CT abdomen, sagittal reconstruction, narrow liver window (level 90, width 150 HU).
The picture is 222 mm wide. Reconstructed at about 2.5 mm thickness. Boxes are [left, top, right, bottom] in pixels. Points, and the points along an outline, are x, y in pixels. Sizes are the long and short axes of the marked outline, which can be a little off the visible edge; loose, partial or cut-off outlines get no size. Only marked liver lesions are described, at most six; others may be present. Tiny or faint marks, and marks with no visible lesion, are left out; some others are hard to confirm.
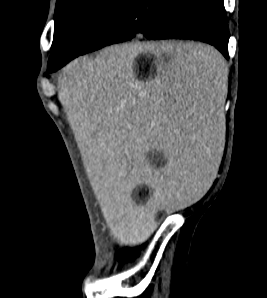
Four focal liver lesions are marked on this plane. (1) Ovoid hypoattenuating mass, 34 x 24 mm, in the right lobe, within [134, 52, 170, 81]. (2) 20 x 17 mm round hypoattenuating lesion in the right hepatic lobe, within [131, 184, 153, 205]. (3) Hypoattenuating lesion, 19 x 16 mm, in the right lobe, within [146, 149, 167, 168]. (4) Hypoattenuating lesion, 9 mm, in the right lobe, within [156, 210, 165, 219]. Lesion 4 is too small to characterize. Lesion 1 is hypoattenuating to the liver parenchyma by about 50 HU (45 versus 95 HU).